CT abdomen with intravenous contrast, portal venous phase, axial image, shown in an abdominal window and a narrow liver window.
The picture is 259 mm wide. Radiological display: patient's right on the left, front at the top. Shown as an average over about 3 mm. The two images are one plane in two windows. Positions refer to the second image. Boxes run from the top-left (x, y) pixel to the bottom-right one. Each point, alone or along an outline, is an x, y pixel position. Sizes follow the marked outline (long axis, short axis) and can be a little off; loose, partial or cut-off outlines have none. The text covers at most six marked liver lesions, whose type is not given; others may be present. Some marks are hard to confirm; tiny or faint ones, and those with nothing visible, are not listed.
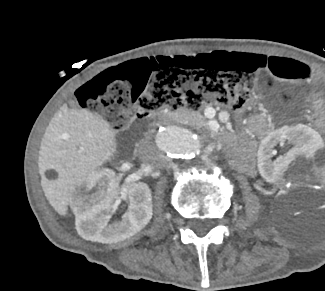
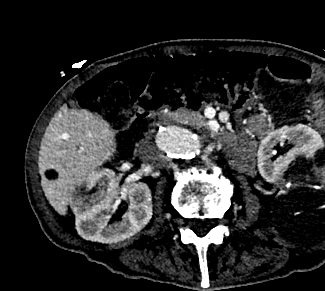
There is a rounded hypoattenuating lesion in the right liver lobe, measuring about 11 by 10 mm. It is hypoattenuating to the liver parenchyma by about 115 HU (10 versus 125 HU). Its margin is well defined. Location on the image: (45, 169) to (57, 179).